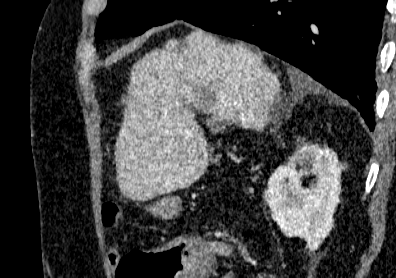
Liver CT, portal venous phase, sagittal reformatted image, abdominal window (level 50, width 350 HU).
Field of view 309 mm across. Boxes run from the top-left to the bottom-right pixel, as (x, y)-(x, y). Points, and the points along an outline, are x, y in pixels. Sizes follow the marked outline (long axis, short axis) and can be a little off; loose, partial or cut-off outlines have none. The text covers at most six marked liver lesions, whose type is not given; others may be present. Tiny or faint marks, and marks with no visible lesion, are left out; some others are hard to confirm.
This plane shows a hypoattenuating focal lesion in the liver, about 28 by 21 mm. It is hypoattenuating to the liver parenchyma by about 50 HU (60 versus 110 HU). Its outline runs through (198, 78) (202, 79) (206, 83) (212, 83) (216, 92) (216, 103) (208, 109) (198, 107) (194, 100) (192, 86) (187, 82) (195, 81).